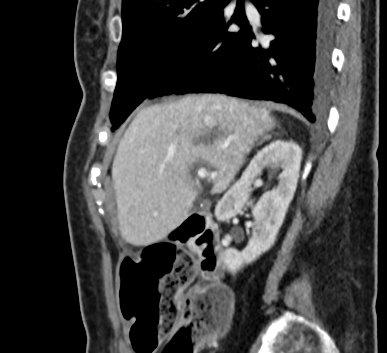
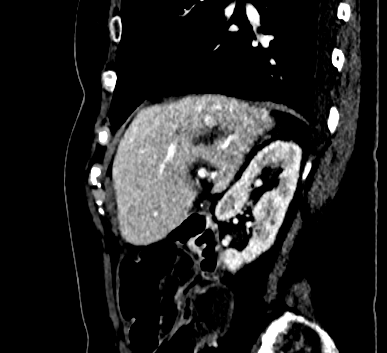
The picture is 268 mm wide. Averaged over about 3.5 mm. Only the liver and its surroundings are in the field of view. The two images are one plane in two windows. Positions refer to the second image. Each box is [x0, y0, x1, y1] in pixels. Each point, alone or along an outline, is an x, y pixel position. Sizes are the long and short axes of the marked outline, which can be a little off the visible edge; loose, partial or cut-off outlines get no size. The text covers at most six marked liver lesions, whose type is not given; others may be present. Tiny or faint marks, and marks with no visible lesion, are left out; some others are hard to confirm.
CT abdomen with intravenous contrast, portal venous phase, sagittal reformat, shown in an abdominal window and a narrow liver window.
A hypoattenuating, poorly enhancing lesion is seen in the right liver lobe. It is hypoattenuating to the liver parenchyma by about 65 HU (35 versus 100 HU). Location on the image: (210, 136).